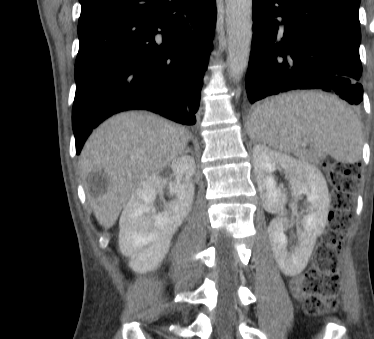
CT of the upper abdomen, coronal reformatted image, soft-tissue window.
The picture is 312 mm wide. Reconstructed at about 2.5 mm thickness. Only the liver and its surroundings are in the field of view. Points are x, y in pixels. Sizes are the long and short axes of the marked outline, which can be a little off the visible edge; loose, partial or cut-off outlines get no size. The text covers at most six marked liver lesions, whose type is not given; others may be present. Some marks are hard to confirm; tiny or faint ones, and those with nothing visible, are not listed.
Description: This plane shows a hypoattenuating lesion in the right hepatic lobe, about 2.6 x 2.1 cm. It measures about 35 HU against about 85 HU in the liver around it.
IMPRESSION: Hypoattenuating lesion in the right hepatic lobe, up to 2.6 cm here.